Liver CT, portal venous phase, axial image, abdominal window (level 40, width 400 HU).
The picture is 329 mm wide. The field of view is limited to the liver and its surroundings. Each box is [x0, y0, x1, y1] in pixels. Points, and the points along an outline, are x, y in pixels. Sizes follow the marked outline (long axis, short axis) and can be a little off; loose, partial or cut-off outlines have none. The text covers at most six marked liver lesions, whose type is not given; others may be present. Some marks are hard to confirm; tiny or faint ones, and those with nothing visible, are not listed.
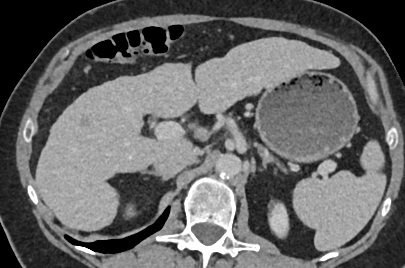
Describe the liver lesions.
A rounded hypoattenuating lesion is seen in the right lobe; it measures about 10 x 9 mm on this slice.
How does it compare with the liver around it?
It is hypoattenuating to the liver parenchyma by about 35 HU (65 versus 100 HU).
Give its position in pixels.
Its edge follows 82,116 88,118 90,122 88,126 80,125 80,119.